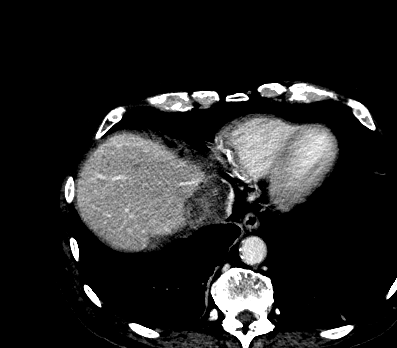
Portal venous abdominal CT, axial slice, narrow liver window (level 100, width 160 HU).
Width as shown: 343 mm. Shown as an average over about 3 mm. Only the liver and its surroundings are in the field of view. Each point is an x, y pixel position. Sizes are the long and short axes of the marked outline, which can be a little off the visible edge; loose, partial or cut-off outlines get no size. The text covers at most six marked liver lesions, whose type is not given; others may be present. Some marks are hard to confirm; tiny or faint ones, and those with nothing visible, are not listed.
FINDINGS: One marked liver lesion appears as two separate parts on this slice. (1a) Hypoattenuating part, 41 by 30 mm, in the liver, at (205, 207). (1b) Hypoattenuating, poorly enhancing part, in the right liver lobe, posteriorly, abutting the liver capsule, at (154, 241). Part 1a is hypoattenuating to the liver parenchyma by about 50 HU (60 versus 110 HU).